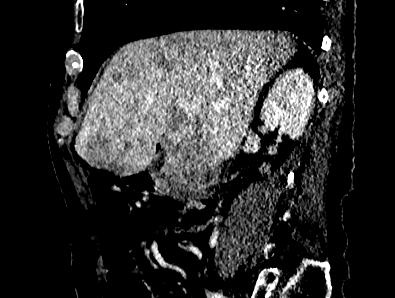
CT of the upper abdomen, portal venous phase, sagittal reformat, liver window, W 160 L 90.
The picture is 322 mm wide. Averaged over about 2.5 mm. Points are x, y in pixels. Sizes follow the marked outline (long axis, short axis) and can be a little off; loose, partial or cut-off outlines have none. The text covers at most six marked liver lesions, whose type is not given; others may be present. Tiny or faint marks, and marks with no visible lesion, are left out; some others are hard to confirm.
Description: There are at least six marked areas on this plane; they are parts of at least four liver lesions. (1a) Large hypoattenuating part in the liver, at (198, 167). Only its margin lies in this plane. (2) Hypoattenuating lesion, in the liver, at (106, 151). (1b) Hypoattenuating part, in the liver, at (177, 121). This plane passes near its edge. (1c) Hypoattenuating part in the liver, at (194, 135). This plane passes near its edge. (3) Mildly hypoattenuating lesion in the liver, at (130, 74). (4) Ovoid hypoattenuating lesion, 1.1 x 0.7 cm, in the liver, at (177, 40). Part 1a's attenuation is about 80 HU; the adjacent liver is about 100 HU.
Conclusion: Multiple liver lesions. All are hypoattenuating to the liver.